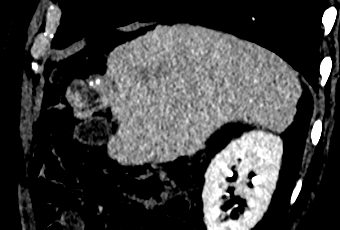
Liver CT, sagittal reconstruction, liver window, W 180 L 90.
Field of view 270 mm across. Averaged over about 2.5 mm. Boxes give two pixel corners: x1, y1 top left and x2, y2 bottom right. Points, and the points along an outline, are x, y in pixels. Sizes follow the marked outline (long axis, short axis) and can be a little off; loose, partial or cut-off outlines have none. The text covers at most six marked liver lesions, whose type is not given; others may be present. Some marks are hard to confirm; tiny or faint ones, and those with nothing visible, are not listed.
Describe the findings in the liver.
A round hypoattenuating lesion is seen in the liver; it measures about 3.0 x 2.7 cm on this plane.
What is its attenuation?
It is hypoattenuating to the liver parenchyma by about 50 HU (55 versus 105 HU). It is heterogeneous, ranging from about 20 to 105 HU.
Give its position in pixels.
It lies within x1=67 y1=82 x2=101 y2=115.